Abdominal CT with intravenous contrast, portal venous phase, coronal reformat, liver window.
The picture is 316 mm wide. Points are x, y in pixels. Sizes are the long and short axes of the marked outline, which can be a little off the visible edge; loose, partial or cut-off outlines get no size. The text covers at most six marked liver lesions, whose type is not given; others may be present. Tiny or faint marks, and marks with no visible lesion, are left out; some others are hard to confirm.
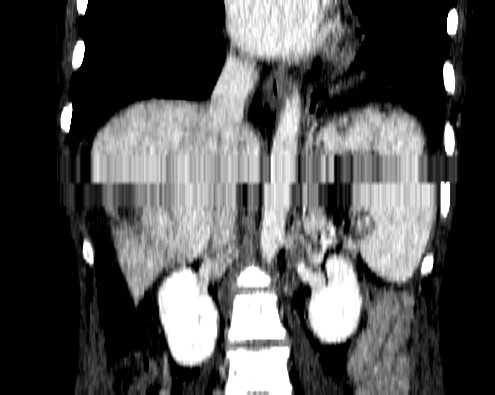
FINDINGS: At least three marked liver lesions are seen on this plane. (1) Hypoattenuating lesion in the right lobe, at (126, 202). (2) Hypoattenuating focal lesion, in the liver, at (338, 129). (3) Hypoattenuating focal lesion, in the liver, at (349, 119). Lesion 1's attenuation is about 75 HU; the adjacent liver is about 150 HU. It enhances unevenly, from about 50 to 110 HU.
Summary: Multiple liver lesions. All are hypoattenuating to the liver.